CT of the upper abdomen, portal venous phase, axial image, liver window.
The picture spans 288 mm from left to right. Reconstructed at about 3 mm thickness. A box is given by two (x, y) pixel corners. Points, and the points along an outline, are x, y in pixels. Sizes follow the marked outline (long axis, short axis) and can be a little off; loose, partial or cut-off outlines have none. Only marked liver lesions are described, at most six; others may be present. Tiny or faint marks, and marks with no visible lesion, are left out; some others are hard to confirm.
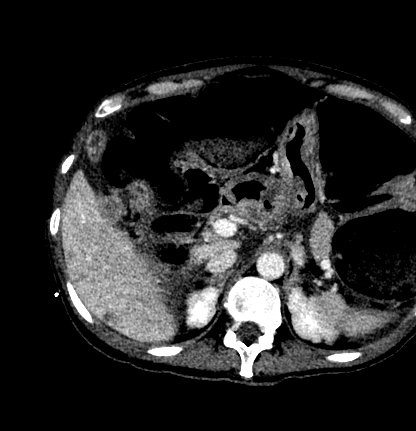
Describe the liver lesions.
This slice shows a hypoattenuating lesion in the right liver lobe, toward the back. This slice passes near its lower end.
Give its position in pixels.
Position: (109, 317).